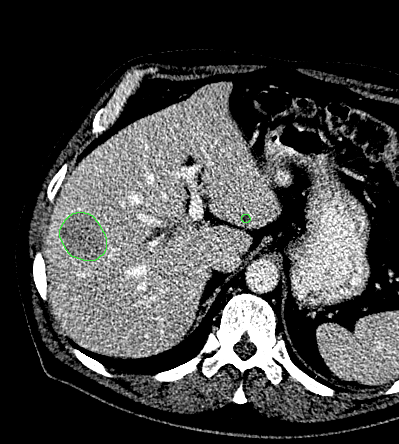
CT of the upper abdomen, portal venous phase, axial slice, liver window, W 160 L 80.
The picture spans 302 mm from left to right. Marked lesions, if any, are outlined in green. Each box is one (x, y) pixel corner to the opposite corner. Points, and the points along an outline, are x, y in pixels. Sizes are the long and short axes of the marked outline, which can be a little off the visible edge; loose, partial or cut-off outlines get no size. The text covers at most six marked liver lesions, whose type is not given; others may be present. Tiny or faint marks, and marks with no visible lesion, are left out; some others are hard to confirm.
Two focal liver lesions are marked on this slice. (1) 3.8 x 3.0 cm hypoattenuating mass in the right liver lobe, at (82, 236). (2) 0.6 cm hypoattenuating lesion in the liver, at (245, 218). Lesion 2 is too small to characterize. Lesion 1 is hypoattenuating to the liver parenchyma by about 25 HU (75 versus 100 HU).